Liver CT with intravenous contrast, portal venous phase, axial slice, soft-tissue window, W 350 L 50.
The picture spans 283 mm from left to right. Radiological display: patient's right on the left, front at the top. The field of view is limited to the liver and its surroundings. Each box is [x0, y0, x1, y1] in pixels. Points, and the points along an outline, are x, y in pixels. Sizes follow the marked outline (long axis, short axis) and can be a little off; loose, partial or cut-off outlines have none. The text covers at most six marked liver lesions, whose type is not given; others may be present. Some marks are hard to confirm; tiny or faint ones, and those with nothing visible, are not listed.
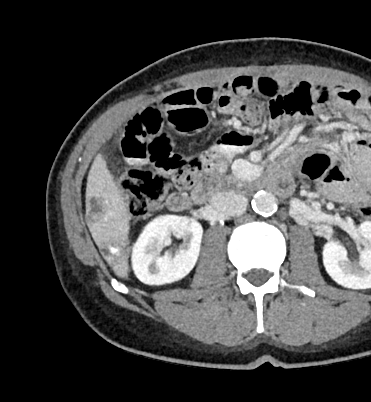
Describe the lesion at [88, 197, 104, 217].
Poorly enhancing, hypoattenuating lesion in the right liver lobe, about 16 x 13 mm. Its attenuation is about 50 HU; the adjacent liver is about 125 HU.
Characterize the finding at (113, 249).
Hyperattenuating lesion in the right hepatic lobe. Its attenuation is about 165 HU; the adjacent liver is about 110 HU.